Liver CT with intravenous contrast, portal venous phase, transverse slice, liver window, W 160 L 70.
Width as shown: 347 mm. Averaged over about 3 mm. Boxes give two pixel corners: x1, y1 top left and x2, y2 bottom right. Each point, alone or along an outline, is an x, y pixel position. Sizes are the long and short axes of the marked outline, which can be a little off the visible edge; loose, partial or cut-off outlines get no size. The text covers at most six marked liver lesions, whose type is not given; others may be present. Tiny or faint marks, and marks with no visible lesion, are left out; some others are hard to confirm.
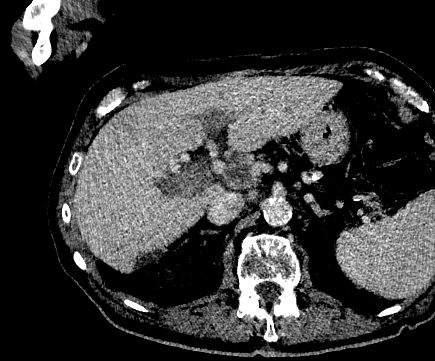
On this image: Two marked liver lesions are seen on this slice. (1) Poorly enhancing, hypoattenuating mass lesion, in the liver, at (197, 177). (2) Poorly enhancing, hypoattenuating focal lesion, in the liver, at (237, 171). It is larger on the slices above. Lesion 1 measures about 50 HU against about 80 HU in the liver around it.
Impression: Multiple liver lesions.